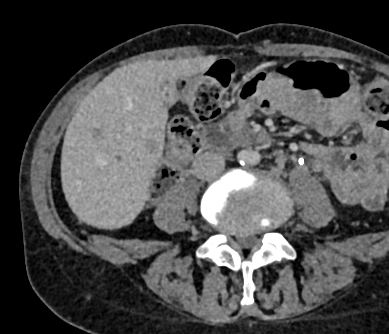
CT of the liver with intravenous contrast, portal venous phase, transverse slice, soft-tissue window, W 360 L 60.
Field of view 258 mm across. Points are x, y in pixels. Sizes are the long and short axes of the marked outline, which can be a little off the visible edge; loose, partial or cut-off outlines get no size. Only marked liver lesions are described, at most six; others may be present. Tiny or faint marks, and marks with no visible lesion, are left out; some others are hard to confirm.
FINDINGS: Three focal liver lesions are marked on this slice. (1) Round hypoattenuating lesion, 11 by 10 mm, in the right lobe, at (151, 145). (2) Hypoattenuating lesion, 9 mm, in the right lobe, at (97, 133). (3) Hypoattenuating lesion, 3 mm, in the right liver lobe, at (119, 158). Lesions 2 and 3 are too small to characterize. Lesion 1 measures about 70 HU against about 95 HU in the liver around it.
Conclusion: Three liver lesions in the right lobe, the largest 1.1 cm on this slice. All are hypoattenuating to the liver.